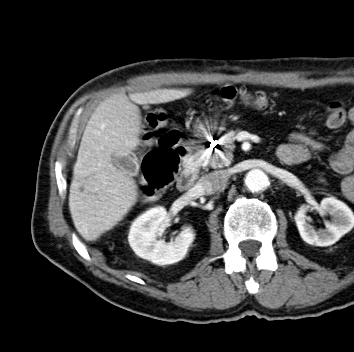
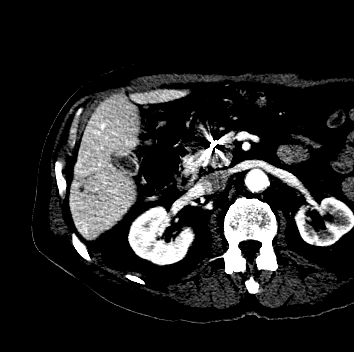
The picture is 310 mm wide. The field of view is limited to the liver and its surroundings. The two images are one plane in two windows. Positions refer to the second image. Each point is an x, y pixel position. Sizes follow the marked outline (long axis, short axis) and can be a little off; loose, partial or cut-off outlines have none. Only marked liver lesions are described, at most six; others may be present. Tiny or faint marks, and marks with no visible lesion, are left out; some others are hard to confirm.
CT of the upper abdomen with intravenous contrast, portal venous phase, axial image, shown in an abdominal window and a narrow liver window.
Findings: There is a hypoattenuating lesion in the right liver lobe. It is larger on the slices above. Location on the image: (81, 188).
Conclusion: Hypoattenuating lesion in the right liver lobe on this slice.